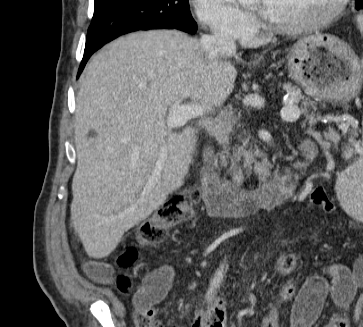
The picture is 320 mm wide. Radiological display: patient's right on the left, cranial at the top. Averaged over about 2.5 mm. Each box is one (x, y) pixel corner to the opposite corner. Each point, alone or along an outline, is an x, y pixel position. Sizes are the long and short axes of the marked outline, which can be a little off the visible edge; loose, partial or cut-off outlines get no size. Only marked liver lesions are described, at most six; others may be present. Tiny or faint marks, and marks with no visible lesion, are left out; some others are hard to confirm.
CT of the liver, portal venous phase, coronal reconstruction, soft-tissue window.
Findings: This plane shows a rounded hypoattenuating focal lesion in the right liver lobe, about 1.0 x 0.9 cm. It is hypoattenuating to the liver parenchyma by about 85 HU (10 versus 95 HU). It is well circumscribed. Position: (87, 129) to (97, 139).
Summary: Rounded hypoattenuating focal lesion, 1.0 cm, in the right liver lobe.